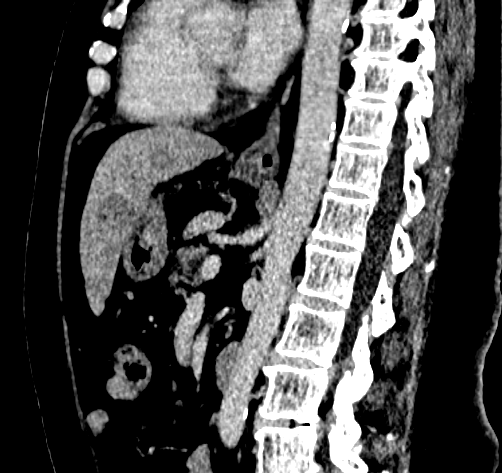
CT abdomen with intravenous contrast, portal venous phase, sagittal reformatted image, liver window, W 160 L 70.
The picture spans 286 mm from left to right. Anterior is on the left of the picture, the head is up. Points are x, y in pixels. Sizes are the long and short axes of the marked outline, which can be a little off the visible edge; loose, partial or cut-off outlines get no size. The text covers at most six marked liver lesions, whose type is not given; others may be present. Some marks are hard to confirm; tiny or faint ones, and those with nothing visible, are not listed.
Findings: This plane shows a mildly hypoattenuating lesion in the left lobe, about 23 x 18 mm. It is hypoattenuating to the liver parenchyma by about 15 HU (60 versus 75 HU).
Summary: Mildly hypoattenuating lesion, 2.3 cm, in the left lobe.